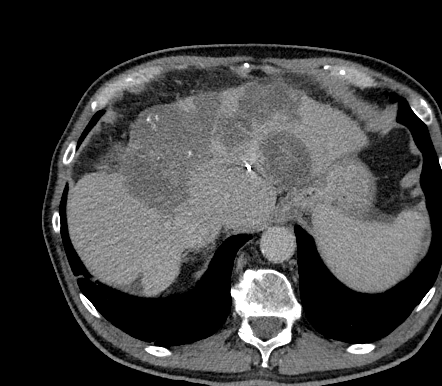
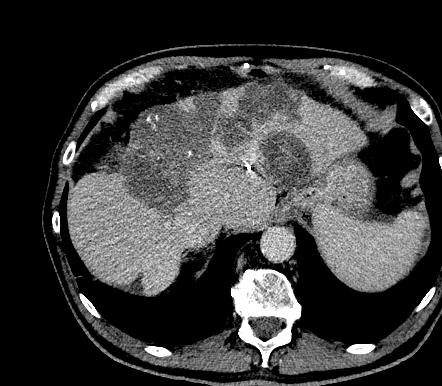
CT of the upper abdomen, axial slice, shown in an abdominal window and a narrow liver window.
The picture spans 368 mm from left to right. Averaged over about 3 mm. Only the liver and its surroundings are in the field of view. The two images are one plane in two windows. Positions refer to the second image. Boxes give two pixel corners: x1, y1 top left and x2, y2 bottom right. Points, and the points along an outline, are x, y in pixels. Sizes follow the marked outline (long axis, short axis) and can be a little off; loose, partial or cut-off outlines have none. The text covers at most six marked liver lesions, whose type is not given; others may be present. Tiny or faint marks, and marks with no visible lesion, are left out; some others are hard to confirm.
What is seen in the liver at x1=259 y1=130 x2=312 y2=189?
Hypoattenuating lesion in the left lobe, about 5.4 x 4.2 cm. It measures about 30 HU against about 75 HU in the liver around it.
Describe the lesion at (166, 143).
Hypoattenuating lesion in the liver, about 16.3 x 8.0 cm overall. Its attenuation is about 35 HU; the adjacent liver is about 75 HU. It could be a cluster of lesions or two adjacent lesions that have merged.